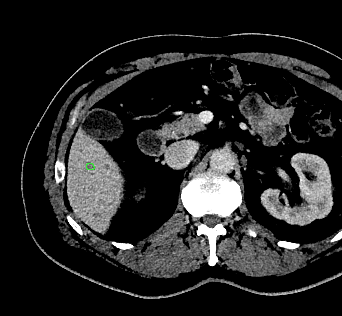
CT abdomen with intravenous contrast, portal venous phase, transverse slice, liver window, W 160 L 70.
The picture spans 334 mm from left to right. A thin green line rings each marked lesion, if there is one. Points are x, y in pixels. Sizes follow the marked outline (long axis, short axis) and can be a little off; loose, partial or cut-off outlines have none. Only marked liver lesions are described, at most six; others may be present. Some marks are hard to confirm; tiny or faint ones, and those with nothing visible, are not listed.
Description: This slice shows a hypoattenuating lesion in the right hepatic lobe, about 6 mm. At this size it is too small to characterize.
Summary: Hypoattenuating lesion in the right hepatic lobe, up to 6 mm here.